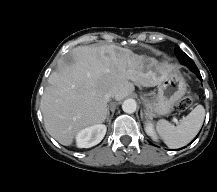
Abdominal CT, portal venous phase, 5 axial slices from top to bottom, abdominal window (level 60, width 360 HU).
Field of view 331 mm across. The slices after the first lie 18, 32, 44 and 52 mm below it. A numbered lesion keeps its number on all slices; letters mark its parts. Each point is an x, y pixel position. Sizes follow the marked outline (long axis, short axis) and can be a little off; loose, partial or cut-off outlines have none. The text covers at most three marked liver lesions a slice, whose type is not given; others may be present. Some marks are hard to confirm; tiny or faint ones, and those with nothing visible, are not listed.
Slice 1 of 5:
This slice shows three marked areas, which belong to two liver lesions. (1a) Large hypoattenuating part, in the left hepatic lobe, at (142, 64). (1b) 2.0 x 1.8 cm round poorly enhancing, hypoattenuating part mostly in the right hepatic lobe, at (68, 59). (2) Hypoattenuating lesion, 0.9 x 0.7 cm, in the left liver lobe, at (106, 54). At this size, lesion 2 is too small to characterize. Part 1a measures about 85 HU against about 105 HU in the liver around it. It could be a cluster of lesions or two adjacent lesions that have merged.
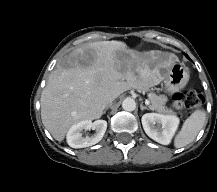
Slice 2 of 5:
There are three marked areas on this slice; they are parts of two liver lesions. (1a) Lobulated hypoattenuating part in the left lobe, 8.5 x 3.9 cm overall, at (125, 61). (1b) 6.1 x 3.2 cm hypoattenuating part in the liver, at (85, 59). (3) Hypoattenuating lesion, 1.2 x 1.2 cm, in the left hepatic lobe, at (163, 71). Part 1a's attenuation is about 70 HU; the adjacent liver is about 105 HU. It could be a cluster of lesions or two adjacent lesions that have merged.
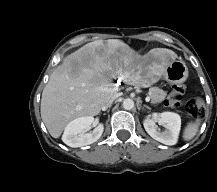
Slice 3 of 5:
(1) Large hypoattenuating lesion in the liver. It is hypoattenuating to the liver parenchyma by about 25 HU (80 versus 105 HU). It could be a cluster of lesions or two adjacent lesions that have merged. Position: (121, 58).
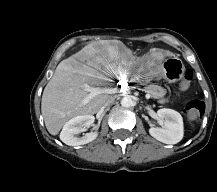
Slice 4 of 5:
There are three marked areas on this slice; they are parts of two liver lesions. (1a) Large lobulated heterogeneously enhancing part, mostly in the left hepatic lobe, at (115, 53). (1b) Mildly hypoattenuating part in the liver, at (80, 59). (4) Hypoattenuating focal lesion in the liver, at (101, 67). Part 1a ranges from about 50 to 120 HU. Its outline is notched, as when neighboring lesions touch.
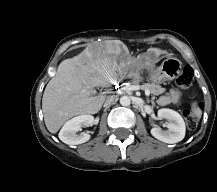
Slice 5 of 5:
(1) There is a large hypoattenuating lesion mostly in the left hepatic lobe. It measures about 80 HU against about 100 HU in the liver around it. It may consist of adjoining lesions. It lies at (114, 52).
Summary: Four marked liver lesions are seen on these slices in both lobes.